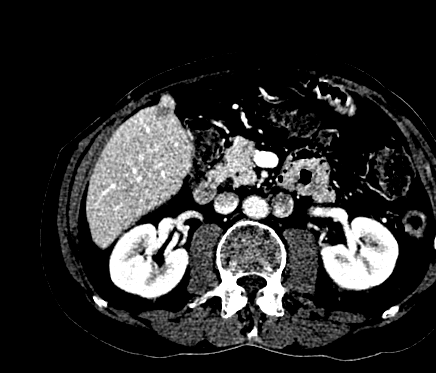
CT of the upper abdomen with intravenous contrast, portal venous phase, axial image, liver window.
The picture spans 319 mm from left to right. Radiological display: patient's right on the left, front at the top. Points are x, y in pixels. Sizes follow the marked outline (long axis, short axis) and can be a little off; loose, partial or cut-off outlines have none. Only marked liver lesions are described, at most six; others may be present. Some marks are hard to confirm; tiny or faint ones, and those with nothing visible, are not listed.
On this image: A hypoattenuating lesion is seen in the liver; it measures about 1.1 x 0.8 cm on this slice. It measures about 75 HU against about 115 HU in the liver around it. It lies at (163, 112).
Conclusion: Hypoattenuating lesion in the liver, 1.1 cm on this slice.